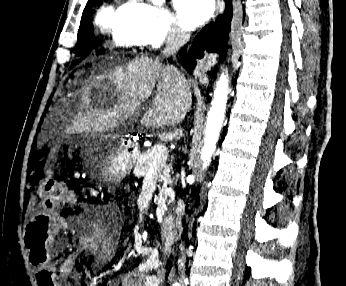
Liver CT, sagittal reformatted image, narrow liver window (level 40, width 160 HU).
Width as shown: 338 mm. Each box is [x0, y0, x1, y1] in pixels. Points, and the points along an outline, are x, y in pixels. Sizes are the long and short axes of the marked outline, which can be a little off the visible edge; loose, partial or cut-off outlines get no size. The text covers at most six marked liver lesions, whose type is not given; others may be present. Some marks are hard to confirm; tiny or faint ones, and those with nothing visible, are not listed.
FINDINGS: A hypoattenuating focal lesion is seen in the left lobe; it measures about 37 x 32 mm on this plane. It measures about 20 HU against about 50 HU in the liver around it. Outline: 103,77 111,78 114,81 117,88 120,91 120,100 112,110 107,111 106,113 98,113 97,111 94,111 90,107 88,94 89,89 92,84 95,81 98,80 99,78.
Conclusion: Hypoattenuating focal lesion in the left lobe, 3.7 cm on this plane.